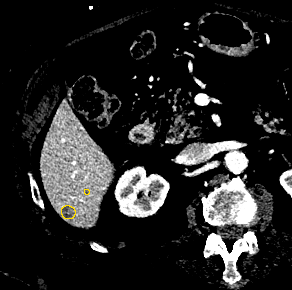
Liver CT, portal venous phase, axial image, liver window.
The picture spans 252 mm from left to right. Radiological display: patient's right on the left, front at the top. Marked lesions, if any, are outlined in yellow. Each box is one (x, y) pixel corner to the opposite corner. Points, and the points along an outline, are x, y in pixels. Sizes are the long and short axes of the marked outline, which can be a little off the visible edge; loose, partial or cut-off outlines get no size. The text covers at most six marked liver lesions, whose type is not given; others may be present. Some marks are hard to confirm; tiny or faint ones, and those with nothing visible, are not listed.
On this image: Two focal liver lesions are marked on this slice. (1) 12 x 10 mm round hypoattenuating focal lesion in the right hepatic lobe, toward the back, at (68, 212). (2) 4 mm hypoattenuating lesion in the right liver lobe, at (86, 191). Lesion 2 is too small to characterize. Lesion 1's attenuation is about 75 HU; the adjacent liver is about 110 HU.
Summary: Two liver lesions in the right lobe, the largest 1.2 cm on this slice.